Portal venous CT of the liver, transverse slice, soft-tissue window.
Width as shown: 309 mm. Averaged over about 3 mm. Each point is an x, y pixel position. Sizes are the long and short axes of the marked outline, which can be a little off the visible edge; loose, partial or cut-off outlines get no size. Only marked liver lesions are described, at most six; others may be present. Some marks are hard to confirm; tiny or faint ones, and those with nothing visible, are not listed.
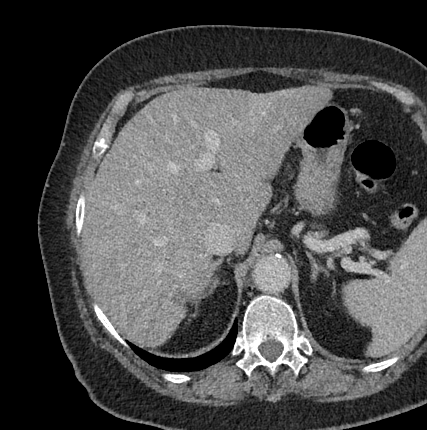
Findings: There is a hypoattenuating lesion in the right hepatic lobe, posteriorly. This slice passes near its lower end. It is hypoattenuating to the liver parenchyma by about 40 HU (30 versus 70 HU). It lies at (180, 297).
Impression: Hypoattenuating lesion in the right hepatic lobe.